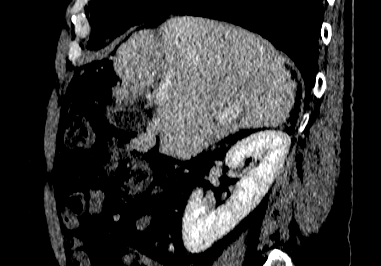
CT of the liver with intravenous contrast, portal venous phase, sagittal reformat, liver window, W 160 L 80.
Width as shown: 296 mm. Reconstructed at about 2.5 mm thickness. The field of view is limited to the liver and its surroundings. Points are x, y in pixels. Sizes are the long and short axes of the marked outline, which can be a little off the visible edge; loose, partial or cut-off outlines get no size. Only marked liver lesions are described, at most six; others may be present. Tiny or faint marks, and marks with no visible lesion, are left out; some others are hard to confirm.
No focal liver lesion is marked on this plane.